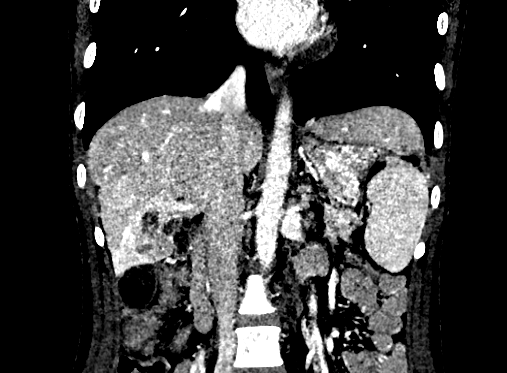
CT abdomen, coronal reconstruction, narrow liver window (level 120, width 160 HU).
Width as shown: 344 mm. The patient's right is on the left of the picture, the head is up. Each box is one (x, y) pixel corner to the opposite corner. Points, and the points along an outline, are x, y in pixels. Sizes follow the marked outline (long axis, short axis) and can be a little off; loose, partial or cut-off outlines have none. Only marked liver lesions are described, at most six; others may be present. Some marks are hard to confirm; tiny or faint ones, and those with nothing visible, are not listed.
- Findings: Hypoattenuating lesion in the right lobe.
- Appearance: Its attenuation is about 115 HU; the adjacent liver is about 160 HU. It is heterogeneous, ranging from about 50 to 155 HU. Its outline is notched, as when neighboring lesions touch.
- Position: (155, 245).
- Impression: Hypoattenuating lesion in the right lobe.